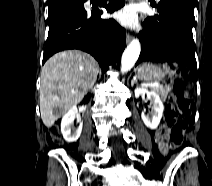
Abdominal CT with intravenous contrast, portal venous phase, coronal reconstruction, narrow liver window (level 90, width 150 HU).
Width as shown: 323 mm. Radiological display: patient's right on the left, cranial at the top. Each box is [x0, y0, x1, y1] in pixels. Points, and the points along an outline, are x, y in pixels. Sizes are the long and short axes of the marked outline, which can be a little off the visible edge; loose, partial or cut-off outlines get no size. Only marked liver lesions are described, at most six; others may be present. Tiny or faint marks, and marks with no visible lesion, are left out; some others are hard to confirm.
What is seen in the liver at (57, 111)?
Hypoattenuating lesion in the right hepatic lobe. It measures about 85 HU against about 115 HU in the liver around it.
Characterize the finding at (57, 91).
Faintly hypoattenuating lesion in the right liver lobe. It measures about 95 HU against about 110 HU in the liver around it.